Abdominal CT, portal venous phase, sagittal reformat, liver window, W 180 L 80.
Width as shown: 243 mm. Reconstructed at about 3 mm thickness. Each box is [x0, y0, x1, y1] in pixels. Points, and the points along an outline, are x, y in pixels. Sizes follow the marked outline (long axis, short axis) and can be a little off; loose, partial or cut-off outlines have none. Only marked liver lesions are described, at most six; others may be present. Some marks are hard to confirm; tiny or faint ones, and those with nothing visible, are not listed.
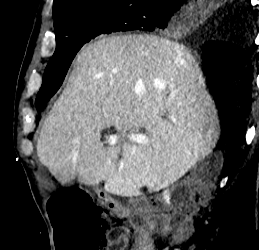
A hypoattenuating lesion is seen in the right liver lobe; it measures about 0.8 cm on this plane. It is too small to characterize. Its bounding box is [140, 185, 147, 193].